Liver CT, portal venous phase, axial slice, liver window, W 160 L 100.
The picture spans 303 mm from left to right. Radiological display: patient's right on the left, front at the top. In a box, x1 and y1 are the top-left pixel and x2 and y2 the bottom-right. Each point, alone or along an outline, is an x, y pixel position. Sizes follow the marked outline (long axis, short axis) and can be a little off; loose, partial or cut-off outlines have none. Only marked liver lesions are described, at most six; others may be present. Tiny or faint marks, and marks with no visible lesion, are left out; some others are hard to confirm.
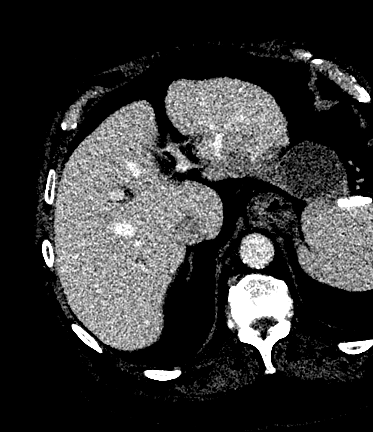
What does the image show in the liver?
A hypoattenuating, poorly enhancing mass lesion is seen in the left liver lobe, abutting the liver capsule; it measures about 54 by 45 mm on this slice.
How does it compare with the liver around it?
It measures about 45 HU against about 120 HU in the liver around it.
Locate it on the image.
Position: x1=279 y1=142 x2=342 y2=197.